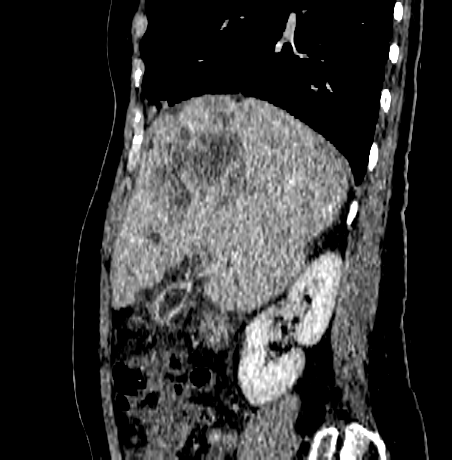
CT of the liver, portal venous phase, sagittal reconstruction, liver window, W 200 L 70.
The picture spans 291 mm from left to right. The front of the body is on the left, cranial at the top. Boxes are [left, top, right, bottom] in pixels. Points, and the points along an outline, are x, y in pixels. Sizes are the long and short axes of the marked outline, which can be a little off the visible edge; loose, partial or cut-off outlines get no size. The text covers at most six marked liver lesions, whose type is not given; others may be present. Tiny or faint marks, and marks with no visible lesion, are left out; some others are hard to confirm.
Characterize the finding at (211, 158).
Large hypoattenuating mass in the liver. Its attenuation is about 60 HU; the adjacent liver is about 90 HU. It enhances only in part, measuring from about 25 to 95 HU. It could be a cluster of lesions or two adjacent lesions that have merged.
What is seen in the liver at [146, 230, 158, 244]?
Hypoattenuating focal lesion in the liver, about 9 x 7 mm. At this size it is too small to characterize.
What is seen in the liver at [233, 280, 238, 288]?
Hypoattenuating focal lesion in the right hepatic lobe, about 6 x 4 mm.